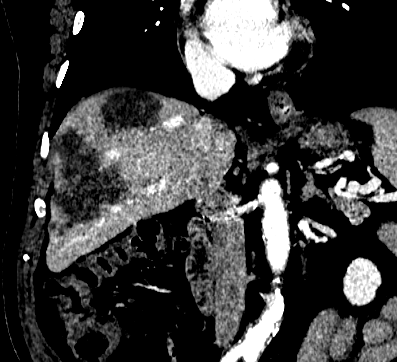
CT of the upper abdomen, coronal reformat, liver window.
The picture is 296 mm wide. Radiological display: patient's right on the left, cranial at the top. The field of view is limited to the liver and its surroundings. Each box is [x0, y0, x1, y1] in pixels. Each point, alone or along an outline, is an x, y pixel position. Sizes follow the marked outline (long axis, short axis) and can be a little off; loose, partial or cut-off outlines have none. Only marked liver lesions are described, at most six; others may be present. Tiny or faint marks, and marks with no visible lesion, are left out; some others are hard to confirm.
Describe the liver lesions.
Two marked liver lesions are seen on this plane. (1) Hypoattenuating lesion, 81 by 54 mm overall, in the right lobe, outline 67,129 78,131 85,144 99,151 106,164 118,166 129,190 129,196 120,203 107,204 97,219 80,223 71,230 57,235 51,230 51,225 58,216 53,204 53,196 58,187 60,164 54,150 54,141 57,135. (2) Ovoid hypoattenuating mass lesion, 46 by 34 mm, in the right hepatic lobe, subcapsular, outline 120,87 142,88 143,90 155,95 159,99 161,103 161,108 158,114 157,121 154,125 148,129 124,128 117,129 114,132 111,132 104,125 101,113 102,103 109,92.
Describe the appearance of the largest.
Lesion 1 measures about 40 HU against about 100 HU in the liver around it. It may consist of adjoining lesions.